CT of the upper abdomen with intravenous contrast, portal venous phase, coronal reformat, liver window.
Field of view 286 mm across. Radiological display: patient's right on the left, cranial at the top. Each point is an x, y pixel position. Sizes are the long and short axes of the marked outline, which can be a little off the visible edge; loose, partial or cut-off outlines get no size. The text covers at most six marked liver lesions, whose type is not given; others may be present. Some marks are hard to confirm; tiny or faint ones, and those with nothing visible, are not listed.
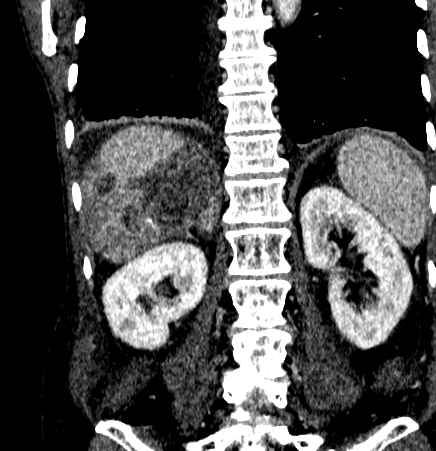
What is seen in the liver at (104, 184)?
Round hypoattenuating, poorly enhancing focal lesion in the right lobe, about 16 x 14 mm. It is hypoattenuating to the liver parenchyma by about 55 HU (45 versus 100 HU).
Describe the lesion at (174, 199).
Hypoattenuating lesion mainly in the right lobe, about 73 x 52 mm. It measures about 55 HU against about 110 HU in the liver around it. It enhances only in part, measuring from about 25 to 95 HU.